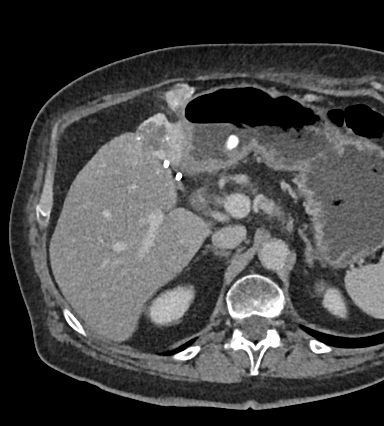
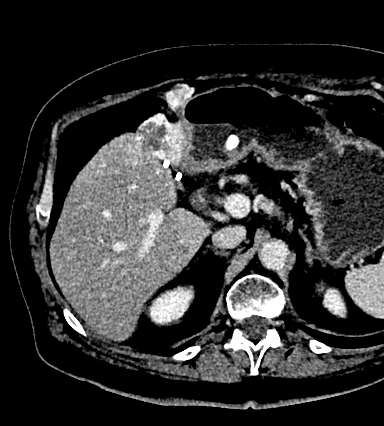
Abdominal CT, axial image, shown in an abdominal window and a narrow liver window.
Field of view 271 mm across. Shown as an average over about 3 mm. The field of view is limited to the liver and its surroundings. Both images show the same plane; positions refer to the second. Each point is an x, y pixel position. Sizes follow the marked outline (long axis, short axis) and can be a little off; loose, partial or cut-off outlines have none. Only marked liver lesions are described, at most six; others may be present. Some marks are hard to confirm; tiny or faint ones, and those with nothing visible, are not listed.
There is a heterogeneous mass in the liver, subcapsular. Its attenuation is heterogeneous, from about 30 to 140 HU. Location on the image: (157, 135).